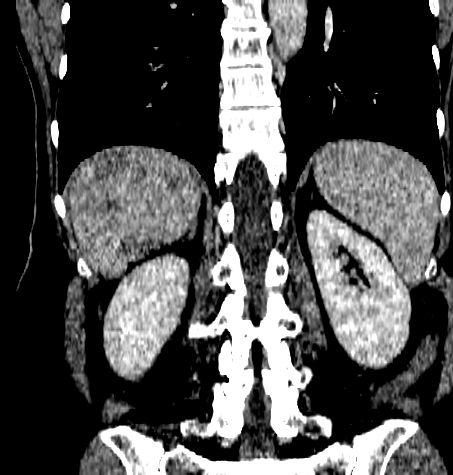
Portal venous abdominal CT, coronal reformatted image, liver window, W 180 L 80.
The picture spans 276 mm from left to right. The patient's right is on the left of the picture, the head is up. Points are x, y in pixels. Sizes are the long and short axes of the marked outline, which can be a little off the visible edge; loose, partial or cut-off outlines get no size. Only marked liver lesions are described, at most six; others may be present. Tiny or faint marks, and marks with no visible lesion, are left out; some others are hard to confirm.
{"findings": "This plane shows five marked liver lesions. (1) Hypoattenuating, poorly enhancing lesion, in the right lobe, abutting the liver capsule, at (133, 245). This plane passes near its edge. (2) Hypoattenuating lesion in the right liver lobe, at (114, 163). (3) 12 x 10 mm hypoattenuating, poorly enhancing lesion in the right liver lobe, at (173, 183). (4) 10 x 9 mm round hypoattenuating, poorly enhancing lesion in the right hepatic lobe, at (110, 207). (5) Hypoattenuating lesion, in the right lobe, at (142, 172). Only its margin lies in this plane.", "appearance": "Lesion 1's attenuation is about 55 HU; the adjacent liver is about 90 HU.", "impression": "Five liver lesions in the right lobe on this plane. All are hypoattenuating to the liver."}